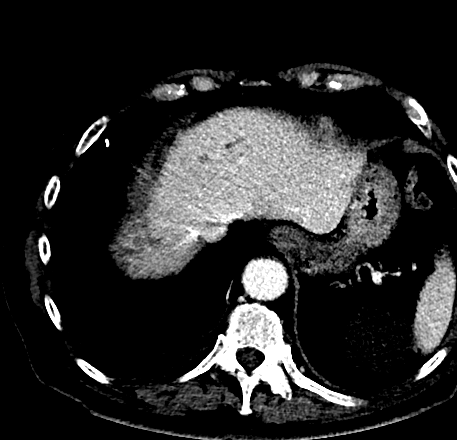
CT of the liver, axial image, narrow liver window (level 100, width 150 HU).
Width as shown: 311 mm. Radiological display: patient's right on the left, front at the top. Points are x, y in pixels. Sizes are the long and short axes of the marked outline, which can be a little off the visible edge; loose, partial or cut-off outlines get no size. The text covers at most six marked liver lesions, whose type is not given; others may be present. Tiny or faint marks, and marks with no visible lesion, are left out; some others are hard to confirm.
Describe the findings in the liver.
A hypoattenuating lesion is seen in the right lobe.
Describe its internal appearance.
It measures about 85 HU against about 110 HU in the liver around it.
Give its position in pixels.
Location on the image: (137, 242).